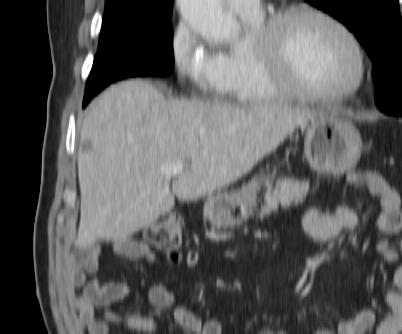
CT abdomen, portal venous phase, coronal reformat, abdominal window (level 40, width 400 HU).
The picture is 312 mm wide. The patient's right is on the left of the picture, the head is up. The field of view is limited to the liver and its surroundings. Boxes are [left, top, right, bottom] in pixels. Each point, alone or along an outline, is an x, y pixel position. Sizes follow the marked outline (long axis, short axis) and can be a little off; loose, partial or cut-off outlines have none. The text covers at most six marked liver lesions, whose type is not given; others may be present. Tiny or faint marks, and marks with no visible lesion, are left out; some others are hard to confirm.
Description: This plane shows a hypoattenuating lesion in the right liver lobe, about 1.1 x 0.9 cm. Its attenuation is about 40 HU; the adjacent liver is about 90 HU. Its outline runs through 86,138 86,141 91,142 92,145 89,153 83,153 83,151 81,150 81,142 85,142.
Impression: Hypoattenuating lesion in the right liver lobe, up to 1.1 cm here.